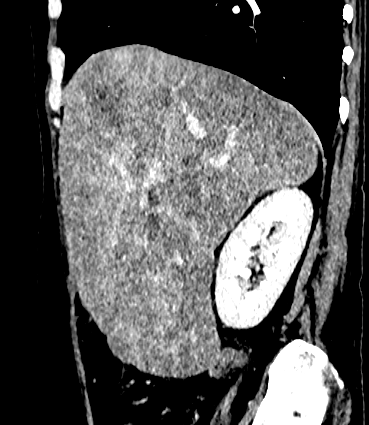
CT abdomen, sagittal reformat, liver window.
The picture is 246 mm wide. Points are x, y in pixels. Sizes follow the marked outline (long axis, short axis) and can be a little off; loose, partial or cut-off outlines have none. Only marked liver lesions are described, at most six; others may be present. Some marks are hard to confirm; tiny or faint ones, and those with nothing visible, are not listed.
FINDINGS: This plane shows at least four marked areas, which belong to at least three liver lesions. (1a) Large faintly hypoattenuating part, mainly in the right lobe, at (190, 193). (2) Large hypoattenuating mass lesion in the liver, at (104, 91). (1b) Lobulated heterogeneous part in the liver, at (134, 267). (3) 16 by 12 mm oval hypoattenuating focal lesion in the liver, at (122, 348). Part 1a is hypoattenuating to the liver parenchyma by about 10 HU (45 versus 55 HU). Its outline is notched, as when neighboring lesions touch.
IMPRESSION: Multiple liver lesions.